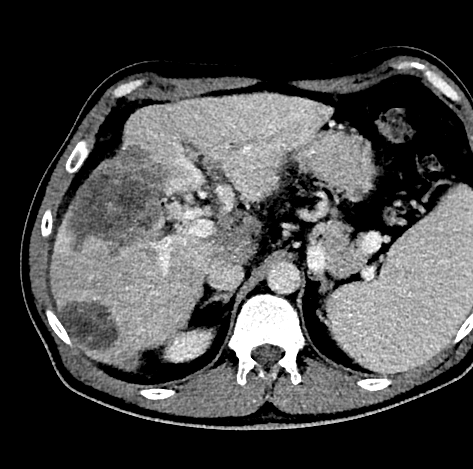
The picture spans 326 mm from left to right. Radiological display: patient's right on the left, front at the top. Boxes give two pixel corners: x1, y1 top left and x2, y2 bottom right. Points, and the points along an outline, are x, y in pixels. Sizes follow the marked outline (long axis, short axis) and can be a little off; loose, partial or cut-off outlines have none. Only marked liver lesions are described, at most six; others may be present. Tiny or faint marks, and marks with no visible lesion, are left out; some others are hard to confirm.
Portal venous CT of the liver, transverse slice, narrow liver window (level 60, width 180 HU).
{"findings": "This slice shows three marked areas, which belong to two liver lesions. (1a) Poorly enhancing, hypoattenuating part, 86 by 56 mm, mostly in the right hepatic lobe, abutting the liver capsule, outline 128,146 143,149 154,162 164,166 168,171 161,188 159,219 145,235 120,247 114,255 111,253 112,246 97,237 90,237 79,250 74,250 71,246 72,234 67,225 67,218 80,188 96,170. (2) Ovoid hypoattenuating lesion, 44 by 32 mm, in the right liver lobe, outline 92,301 98,302 108,308 118,330 118,337 116,341 106,350 92,350 78,343 70,335 61,318 61,310 66,304 70,302. (1b) Hypoattenuating part, in the liver, at (231, 239).", "appearance": "Part 1a is hypoattenuating to the liver parenchyma by about 40 HU (40 versus 80 HU).", "impression": "Multiple liver lesions, up to 8.6 cm here. All are hypoattenuating to the liver."}